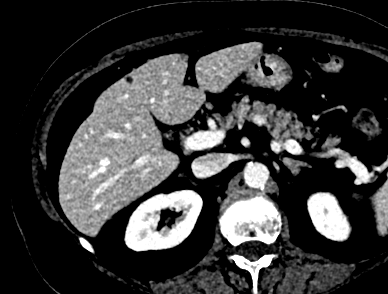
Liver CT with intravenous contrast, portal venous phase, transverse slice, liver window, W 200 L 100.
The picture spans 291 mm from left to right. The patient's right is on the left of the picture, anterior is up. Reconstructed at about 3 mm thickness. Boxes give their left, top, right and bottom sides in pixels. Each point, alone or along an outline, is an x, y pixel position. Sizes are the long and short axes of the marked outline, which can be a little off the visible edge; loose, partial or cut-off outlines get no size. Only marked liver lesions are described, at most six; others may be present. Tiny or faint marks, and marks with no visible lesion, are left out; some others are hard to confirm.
A hypoattenuating focal lesion is seen in the right hepatic lobe, anteriorly, abutting the liver capsule; it measures about 0.6 cm on this slice. At this size it is too small to characterize. Its outline runs through (128, 76) (132, 79) (130, 83) (126, 81) (126, 77).